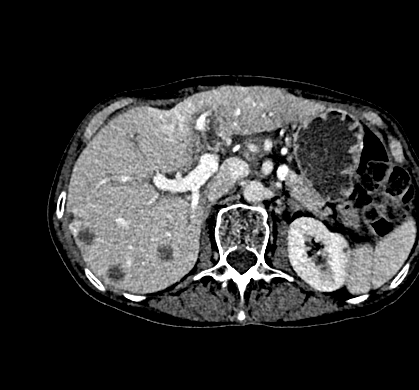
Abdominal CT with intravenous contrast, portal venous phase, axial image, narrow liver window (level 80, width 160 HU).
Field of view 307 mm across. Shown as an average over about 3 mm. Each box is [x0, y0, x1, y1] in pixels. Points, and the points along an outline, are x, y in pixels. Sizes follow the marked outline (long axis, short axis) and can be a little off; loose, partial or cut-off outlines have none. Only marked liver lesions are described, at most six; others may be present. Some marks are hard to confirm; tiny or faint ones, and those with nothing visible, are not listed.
On this image: This slice shows three marked liver lesions. (1) Poorly enhancing, hypoattenuating focal lesion, in the right liver lobe, at (85, 236). This slice passes near its lower end. (2) 13 by 12 mm round poorly enhancing, hypoattenuating focal lesion in the right liver lobe, toward the back, within [107, 265, 124, 281]. (3) Rounded poorly enhancing, hypoattenuating focal lesion, 12 by 11 mm, in the right lobe, toward the back, within [158, 246, 172, 260]. Lesion 1 is hypoattenuating to the liver parenchyma by about 50 HU (50 versus 100 HU).
Summary: Multiple liver lesions in the right lobe. All are hypoattenuating to the liver.